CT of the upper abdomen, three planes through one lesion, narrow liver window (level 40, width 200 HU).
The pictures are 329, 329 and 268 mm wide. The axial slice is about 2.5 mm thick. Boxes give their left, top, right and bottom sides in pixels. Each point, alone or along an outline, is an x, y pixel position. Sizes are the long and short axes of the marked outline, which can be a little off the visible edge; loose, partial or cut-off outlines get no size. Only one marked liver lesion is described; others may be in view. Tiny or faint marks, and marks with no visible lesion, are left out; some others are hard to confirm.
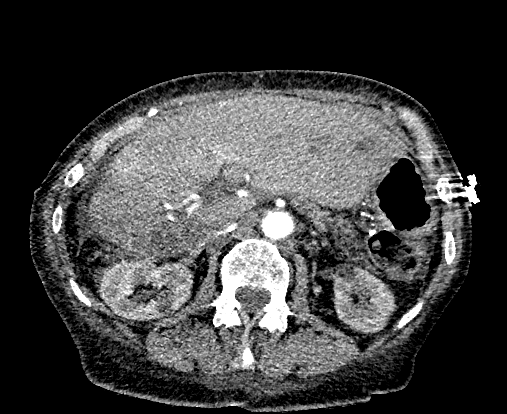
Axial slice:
There is an ovoid lesion in the left liver lobe, measuring about 1.3 x 0.8 cm. Location on the image: left=356, top=138, right=374, bottom=152.
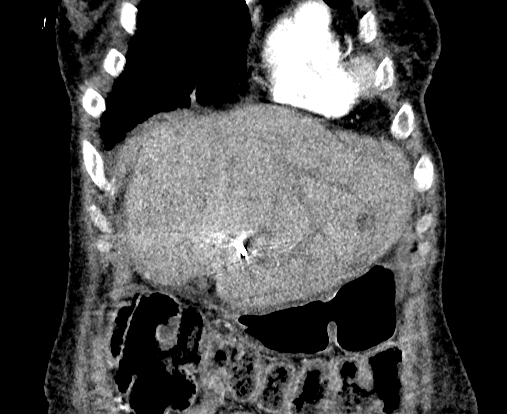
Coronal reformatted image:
1.2 x 1.1 cm. It lies within left=356, top=214, right=374, bottom=230.
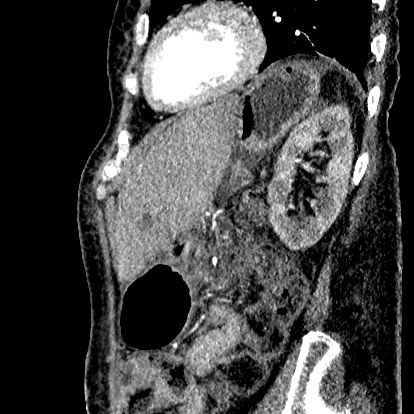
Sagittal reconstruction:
1.1 x 0.9 cm. Position: left=139, top=214, right=152, bottom=230.
Conclusion: The lesion is 1.3 x 1.0 x 1.1 cm in extent (transverse x anteroposterior x craniocaudal), about 0.62 mL.